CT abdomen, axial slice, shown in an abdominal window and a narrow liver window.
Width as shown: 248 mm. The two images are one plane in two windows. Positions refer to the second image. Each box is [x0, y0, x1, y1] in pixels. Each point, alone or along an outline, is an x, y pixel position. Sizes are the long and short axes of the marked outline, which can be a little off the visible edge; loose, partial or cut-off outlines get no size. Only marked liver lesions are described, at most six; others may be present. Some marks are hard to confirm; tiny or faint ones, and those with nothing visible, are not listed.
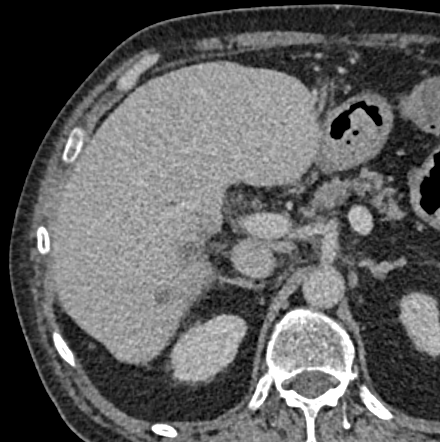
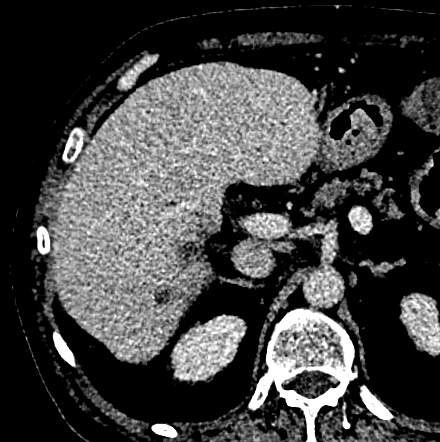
Two focal liver lesions are marked on this slice. (1) Lobulated hypoattenuating mass, mainly in the right lobe, at (188, 252). It is larger on the slices above. (2) Rounded hypoattenuating focal lesion, 11 by 10 mm, in the right lobe, posteriorly, within [155, 288, 172, 304]. Lesion 1's attenuation is about 50 HU; the adjacent liver is about 90 HU. It could be a cluster of lesions or two adjacent lesions that have merged.